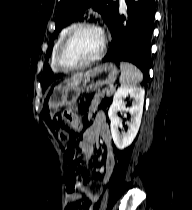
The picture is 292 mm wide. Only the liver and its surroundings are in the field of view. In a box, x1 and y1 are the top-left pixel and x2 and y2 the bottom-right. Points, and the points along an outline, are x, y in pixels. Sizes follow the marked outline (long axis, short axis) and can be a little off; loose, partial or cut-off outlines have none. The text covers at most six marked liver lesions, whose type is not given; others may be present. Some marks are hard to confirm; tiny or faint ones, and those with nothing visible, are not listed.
Portal venous CT of the liver, sagittal reformatted image, narrow liver window (level 100, width 180 HU).
At least two marked liver lesions are seen on this plane. (1) Hypoattenuating lesion in the left hepatic lobe, at (56, 98). This plane passes near its edge. (2) 13 by 11 mm rounded hypoattenuating, poorly enhancing lesion in the left liver lobe, within x1=68 y1=91 x2=75 y2=97. Lesion 1 is hypoattenuating to the liver parenchyma by about 25 HU (60 versus 85 HU).